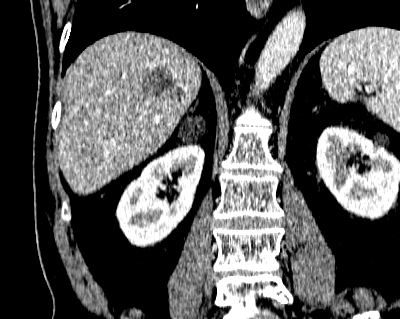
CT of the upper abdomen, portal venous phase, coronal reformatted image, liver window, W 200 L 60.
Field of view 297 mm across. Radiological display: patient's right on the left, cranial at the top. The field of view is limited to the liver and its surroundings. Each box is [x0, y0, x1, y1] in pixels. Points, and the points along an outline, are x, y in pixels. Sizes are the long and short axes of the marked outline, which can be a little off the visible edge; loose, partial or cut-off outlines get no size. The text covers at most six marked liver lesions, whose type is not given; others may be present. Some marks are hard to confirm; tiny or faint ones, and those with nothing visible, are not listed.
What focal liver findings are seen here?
This plane shows an ovoid hypoattenuating mass lesion in the right hepatic lobe, about 3.4 x 2.5 cm.
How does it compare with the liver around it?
Its attenuation is about 45 HU; the adjacent liver is about 90 HU. It enhances only in part, measuring from about 10 to 75 HU.
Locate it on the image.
Its bounding box is [142, 65, 183, 100].